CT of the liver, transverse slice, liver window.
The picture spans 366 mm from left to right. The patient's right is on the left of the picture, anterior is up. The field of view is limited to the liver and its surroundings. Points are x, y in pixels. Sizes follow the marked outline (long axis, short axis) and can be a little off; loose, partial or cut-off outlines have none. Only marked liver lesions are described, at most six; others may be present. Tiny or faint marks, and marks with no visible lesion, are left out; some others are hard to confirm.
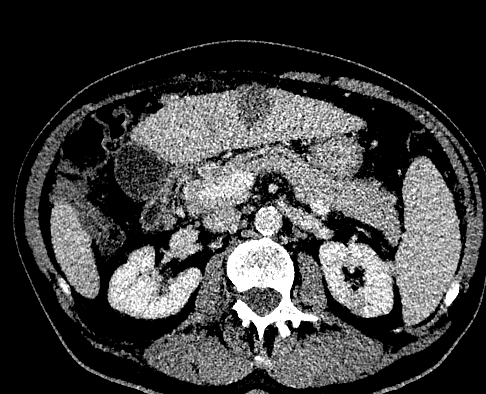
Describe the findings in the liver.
A hypoattenuating mass lesion is seen in the left liver lobe, abutting the liver capsule. It is larger on the slices above.
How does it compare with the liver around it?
It is hypoattenuating to the liver parenchyma by about 45 HU (40 versus 85 HU).
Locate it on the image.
Location on the image: (254, 103).